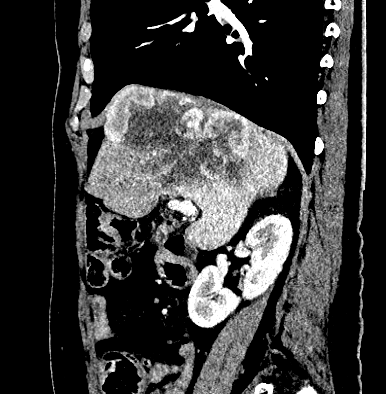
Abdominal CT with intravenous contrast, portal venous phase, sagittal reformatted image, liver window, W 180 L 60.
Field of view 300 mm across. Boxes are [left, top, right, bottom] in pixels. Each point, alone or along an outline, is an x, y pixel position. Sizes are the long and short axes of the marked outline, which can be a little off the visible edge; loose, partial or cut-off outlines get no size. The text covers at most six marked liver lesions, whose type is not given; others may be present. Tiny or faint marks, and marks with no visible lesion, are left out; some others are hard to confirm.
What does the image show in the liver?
Large lobulated hypoattenuating mass in the liver.
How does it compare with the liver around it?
Its attenuation is about 50 HU; the adjacent liver is about 85 HU. It enhances only in part, measuring from about 15 to 110 HU. Its outline is notched, as when neighboring lesions touch.
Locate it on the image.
Location on the image: (173, 137).